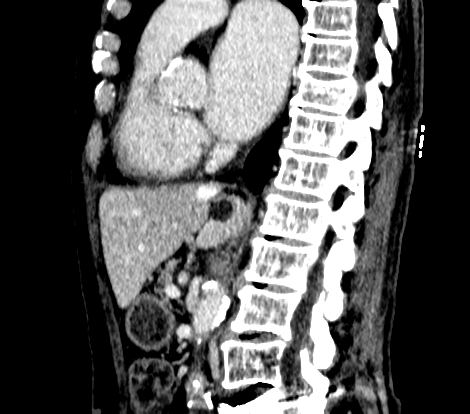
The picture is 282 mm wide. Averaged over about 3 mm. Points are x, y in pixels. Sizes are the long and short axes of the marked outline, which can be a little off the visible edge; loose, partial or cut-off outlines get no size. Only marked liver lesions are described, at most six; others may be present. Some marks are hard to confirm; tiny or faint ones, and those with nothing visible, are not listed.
Portal venous abdominal CT, sagittal reformatted image, liver window, W 180 L 90.
Description: There is a round hypoattenuating lesion in the liver, measuring about 1.5 x 1.4 cm. It measures about 20 HU against about 115 HU in the liver around it. It is well circumscribed.
IMPRESSION: Round hypoattenuating lesion in the liver, 1.5 cm on this plane.